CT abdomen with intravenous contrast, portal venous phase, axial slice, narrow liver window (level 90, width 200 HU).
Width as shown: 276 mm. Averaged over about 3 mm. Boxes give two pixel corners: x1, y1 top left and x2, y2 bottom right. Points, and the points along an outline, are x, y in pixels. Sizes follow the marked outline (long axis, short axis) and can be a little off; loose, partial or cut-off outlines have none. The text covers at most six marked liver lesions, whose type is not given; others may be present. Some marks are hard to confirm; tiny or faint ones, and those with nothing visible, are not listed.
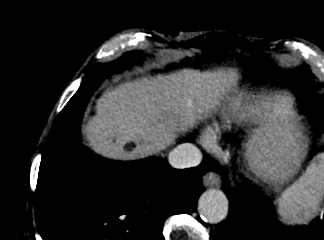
This slice shows a hypoattenuating lesion in the liver, about 11 by 9 mm. Its attenuation is about 15 HU; the adjacent liver is about 90 HU. It is well circumscribed. Position: x1=124 y1=141 x2=135 y2=151.